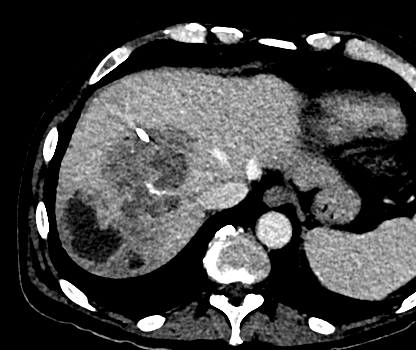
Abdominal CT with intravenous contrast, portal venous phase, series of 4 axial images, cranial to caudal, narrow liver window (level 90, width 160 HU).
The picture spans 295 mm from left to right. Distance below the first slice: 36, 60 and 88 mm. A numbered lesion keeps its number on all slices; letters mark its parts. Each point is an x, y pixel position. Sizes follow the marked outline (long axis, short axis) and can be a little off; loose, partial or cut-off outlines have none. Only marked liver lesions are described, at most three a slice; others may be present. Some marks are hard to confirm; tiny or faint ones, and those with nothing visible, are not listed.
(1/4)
(1) This slice shows a lobulated hypoattenuating lesion mainly in the right lobe, about 118 x 72 mm overall. It is hypoattenuating to the liver parenchyma by about 35 HU (65 versus 100 HU). It enhances only in part, measuring from about 20 to 95 HU.
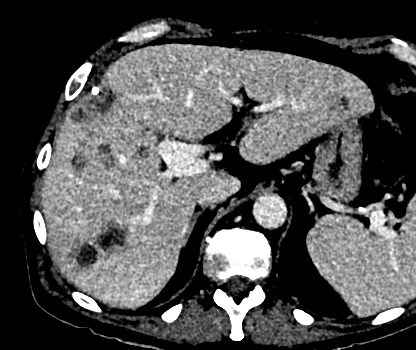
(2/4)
This slice shows six marked areas, which belong to four liver lesions. (1) Hypoattenuating mass lesion in the right liver lobe, posteriorly, at (112, 238). This slice passes near its lower end. (2) 34 x 15 mm hypoattenuating lesion in the right liver lobe, anteriorly, at (102, 105). (3a) Hypoattenuating part, in the right lobe, at (109, 161). This slice passes near its upper end. Lesion 1's attenuation is about 40 HU; the adjacent liver is about 105 HU. It enhances only in part, measuring from about 15 to 80 HU.
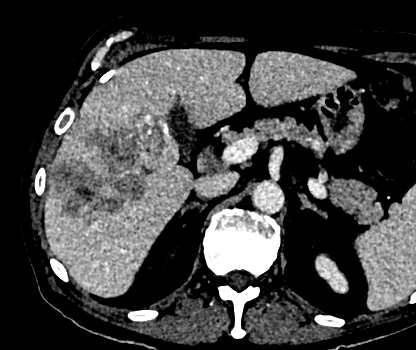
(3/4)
(3) Hypoattenuating lesion mostly in the right hepatic lobe, about 94 x 58 mm. It is hypoattenuating to the liver parenchyma by about 25 HU (80 versus 105 HU). It enhances unevenly, from about 55 to 110 HU.
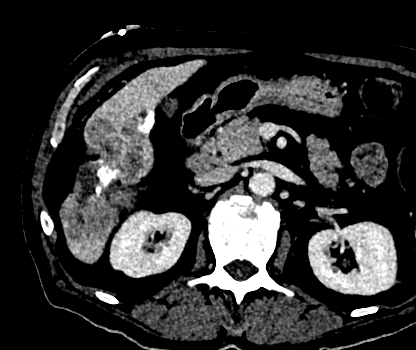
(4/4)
(3) This slice shows a hypoattenuating mass lesion in the right liver lobe, subcapsular, about 106 x 50 mm overall. Its attenuation is about 75 HU; the adjacent liver is about 110 HU. It enhances only in part, measuring from about 30 to 115 HU.
Summary: Marked liver lesions in both lobes, with areas that join one another between slices.